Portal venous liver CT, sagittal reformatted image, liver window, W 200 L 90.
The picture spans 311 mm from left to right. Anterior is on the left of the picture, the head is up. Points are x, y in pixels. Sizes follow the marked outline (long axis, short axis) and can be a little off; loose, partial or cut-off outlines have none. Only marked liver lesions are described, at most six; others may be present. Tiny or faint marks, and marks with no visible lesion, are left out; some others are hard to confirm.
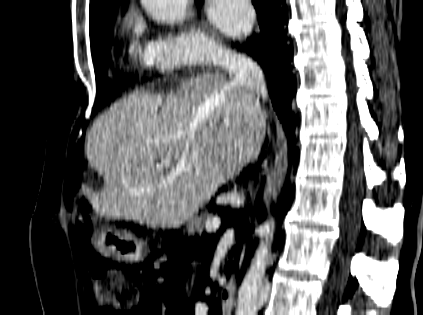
Description: Hypoattenuating focal lesion in the left lobe, abutting the liver capsule, about 2.0 x 1.5 cm. It measures about 20 HU against about 105 HU in the liver around it. Its margin is well defined.
Summary: Hypoattenuating focal lesion in the left lobe, up to 2.0 cm here.